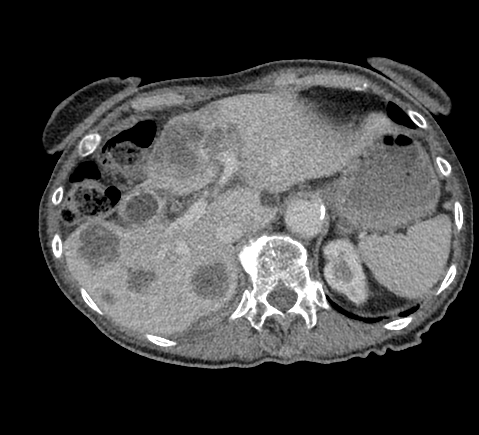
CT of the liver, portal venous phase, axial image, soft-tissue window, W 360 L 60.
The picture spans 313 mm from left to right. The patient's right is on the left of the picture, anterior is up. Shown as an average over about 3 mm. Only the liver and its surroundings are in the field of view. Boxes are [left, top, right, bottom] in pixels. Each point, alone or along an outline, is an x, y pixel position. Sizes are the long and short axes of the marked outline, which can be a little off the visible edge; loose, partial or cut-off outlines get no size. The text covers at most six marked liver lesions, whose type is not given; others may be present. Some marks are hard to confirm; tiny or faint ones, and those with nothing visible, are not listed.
On this image: Six marked liver lesions are seen on this slice. (1) Large hypoattenuating mass lesion, in the liver, at (186, 147). (2) 30 by 27 mm round hypoattenuating lesion in the right liver lobe, outline 91,224 101,224 117,236 119,239 119,255 116,260 98,267 93,267 79,254 79,235 84,228. (3) 27 by 26 mm hypoattenuating focal lesion mainly in the right lobe, outline 212,262 221,262 224,264 229,273 229,286 226,293 219,298 204,298 194,291 191,284 191,276 197,267. (4) Hypoattenuating lesion, 20 by 17 mm, in the right lobe, toward the back, outline 131,267 139,267 152,271 155,275 154,280 141,291 137,292 130,290 127,284 127,272. (5) 12 by 11 mm round hypoattenuating focal lesion in the liver, outline 262,191 268,191 275,195 276,201 274,205 268,206 261,203 260,194. (6) Hypoattenuating lesion, 9 by 7 mm, in the right lobe, posteriorly, outline 105,292 109,292 113,296 112,303 107,303 102,299 102,295. Lesion 1's attenuation is about 55 HU; the adjacent liver is about 100 HU. It enhances only in part, measuring from about 25 to 100 HU.
Summary: Six liver lesions on this slice. All are hypoattenuating to the liver.